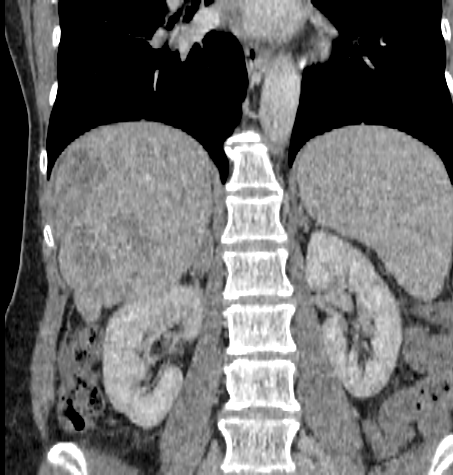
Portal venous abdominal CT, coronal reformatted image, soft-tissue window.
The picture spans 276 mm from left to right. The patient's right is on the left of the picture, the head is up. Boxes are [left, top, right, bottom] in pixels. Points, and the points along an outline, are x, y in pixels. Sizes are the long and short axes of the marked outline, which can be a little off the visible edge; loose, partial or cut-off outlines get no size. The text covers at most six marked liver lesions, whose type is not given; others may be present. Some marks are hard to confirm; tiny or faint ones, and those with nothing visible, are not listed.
Findings: This plane shows three marked areas that join into one lesion outside it. (1a) Lobulated hypoattenuating part, in the right liver lobe, at (85, 173). (1b) Hypoattenuating part in the right liver lobe, at (85, 243). (1c) Hypoattenuating, poorly enhancing part, in the right liver lobe, at (136, 234). Part 1a is hypoattenuating to the liver parenchyma by about 25 HU (60 versus 85 HU). It is partially enhancing, ranging from about 30 to 90 HU. Its outline is notched, as when neighboring lesions touch.